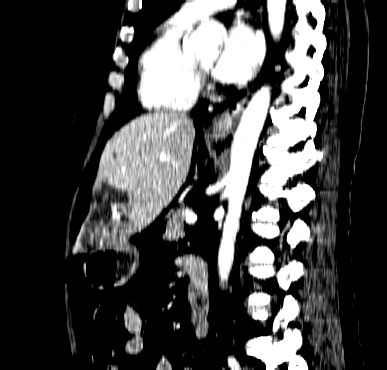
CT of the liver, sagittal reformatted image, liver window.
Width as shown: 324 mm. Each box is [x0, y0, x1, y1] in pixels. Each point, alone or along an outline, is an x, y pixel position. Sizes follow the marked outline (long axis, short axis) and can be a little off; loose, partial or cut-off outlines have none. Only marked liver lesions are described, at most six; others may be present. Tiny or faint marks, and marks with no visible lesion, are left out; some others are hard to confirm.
{"findings": "A hypoattenuating mass lesion is seen in the left lobe; it measures about 64 by 39 mm on this plane.", "appearance": "Its attenuation is about 55 HU; the adjacent liver is about 110 HU. It is heterogeneous, ranging from about 20 to 110 HU.", "position": "It lies within [79, 179, 129, 253].", "impression": "Hypoattenuating mass lesion in the left lobe, up to 6.4 cm here."}